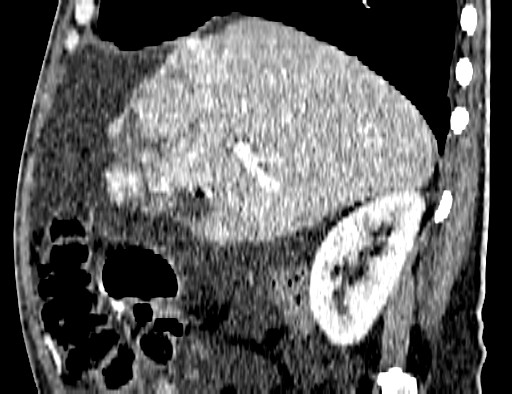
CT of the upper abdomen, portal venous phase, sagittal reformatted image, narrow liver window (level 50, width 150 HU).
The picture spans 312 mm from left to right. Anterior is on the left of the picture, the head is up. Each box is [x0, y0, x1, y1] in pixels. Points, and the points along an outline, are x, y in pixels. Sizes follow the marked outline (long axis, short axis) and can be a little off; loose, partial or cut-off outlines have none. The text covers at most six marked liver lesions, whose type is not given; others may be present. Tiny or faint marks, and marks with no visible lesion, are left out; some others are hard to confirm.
{"findings": "This plane shows at least two marked liver lesions. (1) Large lesion in the liver, at (147, 148). (2) Hyperattenuating lesion in the liver, subcapsular, at (192, 41).", "impression": "Multiple liver lesions."}